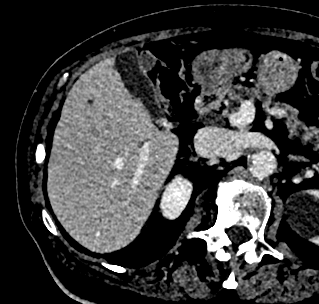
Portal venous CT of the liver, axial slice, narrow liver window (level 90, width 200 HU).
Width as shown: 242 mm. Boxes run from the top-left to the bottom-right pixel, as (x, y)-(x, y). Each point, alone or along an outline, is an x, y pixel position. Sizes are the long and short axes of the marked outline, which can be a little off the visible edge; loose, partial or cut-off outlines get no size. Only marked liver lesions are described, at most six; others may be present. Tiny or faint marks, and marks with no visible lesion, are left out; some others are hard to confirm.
A hypoattenuating focal lesion is seen in the right lobe, anteriorly; it measures about 6 mm on this slice. At this size it is too small to characterize. Outline: (88, 99) (93, 99) (92, 104) (89, 104) (87, 102).